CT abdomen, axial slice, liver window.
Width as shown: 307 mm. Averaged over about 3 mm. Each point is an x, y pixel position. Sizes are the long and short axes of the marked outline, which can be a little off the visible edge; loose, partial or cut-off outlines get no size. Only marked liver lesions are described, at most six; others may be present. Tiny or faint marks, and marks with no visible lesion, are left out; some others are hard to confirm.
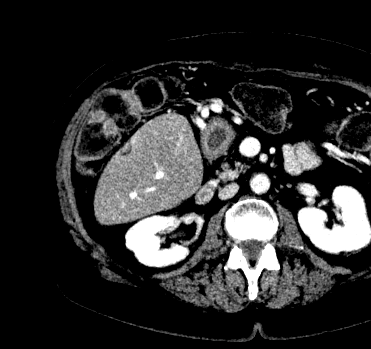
There is a hypoattenuating lesion in the right liver lobe. Location on the image: (127, 150).